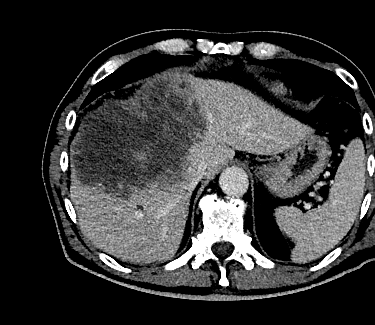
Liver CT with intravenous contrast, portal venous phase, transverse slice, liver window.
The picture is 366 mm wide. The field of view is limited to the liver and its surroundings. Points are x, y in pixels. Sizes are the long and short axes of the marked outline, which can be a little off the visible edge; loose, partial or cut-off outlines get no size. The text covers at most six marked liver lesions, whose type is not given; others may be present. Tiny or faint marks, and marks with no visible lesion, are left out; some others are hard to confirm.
Description: A poorly enhancing, hypoattenuating mass lesion is seen mostly in the right hepatic lobe; it measures about 147 x 109 mm on this slice. It is hypoattenuating to the liver parenchyma by about 55 HU (35 versus 90 HU).
Conclusion: Poorly enhancing, hypoattenuating mass lesion, 14.7 cm, mostly in the right hepatic lobe.